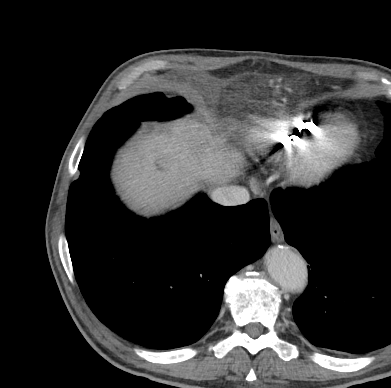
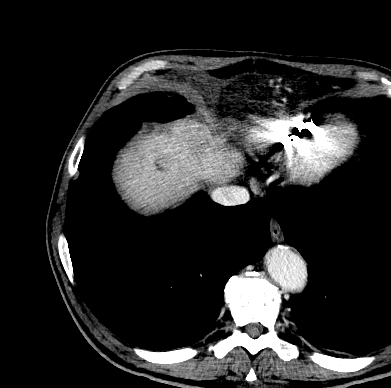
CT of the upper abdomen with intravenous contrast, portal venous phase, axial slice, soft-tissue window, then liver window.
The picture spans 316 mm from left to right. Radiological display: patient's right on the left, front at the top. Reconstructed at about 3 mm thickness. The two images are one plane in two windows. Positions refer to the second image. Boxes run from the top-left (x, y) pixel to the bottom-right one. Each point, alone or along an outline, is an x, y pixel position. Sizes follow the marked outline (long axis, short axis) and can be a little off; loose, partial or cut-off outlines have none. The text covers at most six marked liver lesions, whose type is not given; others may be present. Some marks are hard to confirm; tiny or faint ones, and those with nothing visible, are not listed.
FINDINGS: There is a poorly enhancing, hypoattenuating lesion in the liver, measuring about 1.0 x 0.9 cm. It measures about 55 HU against about 90 HU in the liver around it. Location on the image: (155, 161) to (164, 170).
Impression: Poorly enhancing, hypoattenuating lesion in the liver, up to 1.0 cm here.